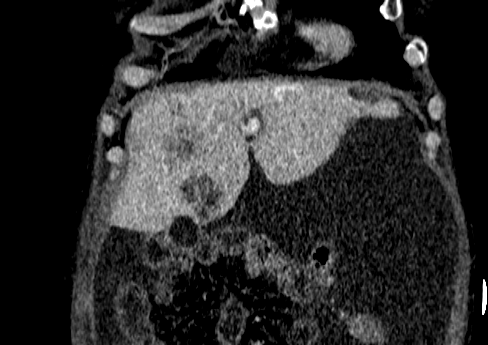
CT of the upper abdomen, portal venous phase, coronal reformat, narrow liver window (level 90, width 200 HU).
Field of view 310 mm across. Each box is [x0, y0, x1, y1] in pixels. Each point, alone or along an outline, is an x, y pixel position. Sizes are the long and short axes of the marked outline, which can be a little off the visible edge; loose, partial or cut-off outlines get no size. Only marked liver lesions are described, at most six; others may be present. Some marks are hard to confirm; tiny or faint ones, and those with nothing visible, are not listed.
- Findings: This plane shows at least three marked areas, which belong to at least two liver lesions. (1a) Round hypoattenuating part, 2.9 x 2.7 cm, mostly in the left hepatic lobe, within [179, 173, 223, 218]. (1b) 2.8 x 2.1 cm ovoid hypoattenuating part in the liver, within [165, 125, 203, 164]. (2) Hypoattenuating, poorly enhancing lesion, 2.1 x 0.9 cm, in the left hepatic lobe, within [349, 85, 381, 101].
- Appearance: Part 1a's attenuation is about 55 HU; the adjacent liver is about 105 HU. It is partially enhancing, ranging from about 25 to 85 HU.
- Impression: Multiple liver lesions, up to 2.9 cm here. All are hypoattenuating to the liver.